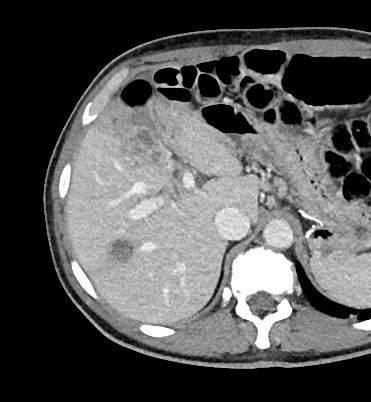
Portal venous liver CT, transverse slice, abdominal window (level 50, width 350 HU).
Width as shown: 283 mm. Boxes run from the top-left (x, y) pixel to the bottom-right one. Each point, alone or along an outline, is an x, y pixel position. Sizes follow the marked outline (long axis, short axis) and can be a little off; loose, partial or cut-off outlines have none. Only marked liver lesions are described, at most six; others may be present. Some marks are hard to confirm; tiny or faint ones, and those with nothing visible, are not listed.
On this image: This slice shows two marked liver lesions. (1) Hypoattenuating mass lesion mainly in the right lobe, at (142, 133). (2) Round hypoattenuating lesion, 22 x 19 mm, in the right lobe, within (107, 239) to (133, 263). Lesion 1's attenuation is about 85 HU; the adjacent liver is about 110 HU. It enhances unevenly, from about 45 to 110 HU.
Conclusion: Multiple liver lesions in the right lobe.